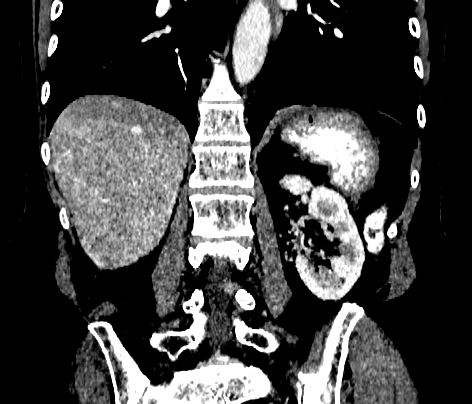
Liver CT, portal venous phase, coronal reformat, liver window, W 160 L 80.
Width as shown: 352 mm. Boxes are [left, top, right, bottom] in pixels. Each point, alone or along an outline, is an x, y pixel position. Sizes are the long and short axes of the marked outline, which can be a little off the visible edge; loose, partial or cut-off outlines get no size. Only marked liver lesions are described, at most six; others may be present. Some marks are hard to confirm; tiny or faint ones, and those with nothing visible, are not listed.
Findings: There is a slightly hypoattenuating lesion in the right hepatic lobe. It measures about 85 HU against about 100 HU in the liver around it. It lies at (153, 197).
Conclusion: Slightly hypoattenuating lesion in the right hepatic lobe on this plane.